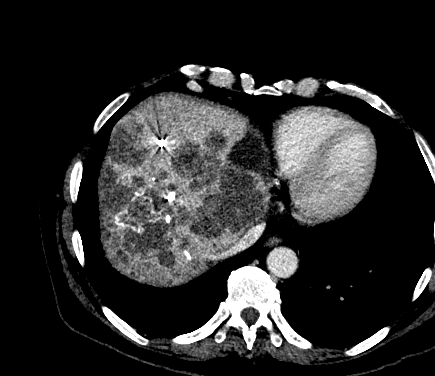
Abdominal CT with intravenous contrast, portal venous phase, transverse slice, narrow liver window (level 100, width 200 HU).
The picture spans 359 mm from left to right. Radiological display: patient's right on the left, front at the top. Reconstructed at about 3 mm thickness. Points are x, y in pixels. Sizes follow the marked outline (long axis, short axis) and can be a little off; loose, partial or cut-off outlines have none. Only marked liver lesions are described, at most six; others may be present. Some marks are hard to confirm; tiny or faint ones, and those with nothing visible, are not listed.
On this image: This slice shows a large lobulated hypoattenuating lesion in the liver, subcapsular. It is hypoattenuating to the liver parenchyma by about 45 HU (70 versus 115 HU). It is heterogeneous, ranging from about 40 to 125 HU. It may consist of adjoining lesions. A markedly hyperattenuating focus of over 1000 HU lies within it. It lies at (158, 233).
Impression: Large lobulated hypoattenuating lesion in the liver.